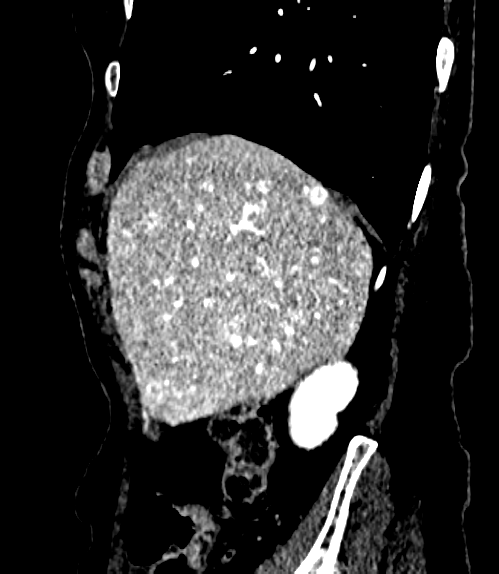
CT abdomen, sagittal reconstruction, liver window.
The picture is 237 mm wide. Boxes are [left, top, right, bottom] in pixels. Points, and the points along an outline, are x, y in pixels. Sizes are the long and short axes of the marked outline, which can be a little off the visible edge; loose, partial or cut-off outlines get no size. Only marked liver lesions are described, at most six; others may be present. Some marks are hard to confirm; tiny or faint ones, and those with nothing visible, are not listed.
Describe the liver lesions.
Round hyperattenuating lesion in the right hepatic lobe, subcapsular, about 10 x 9 mm.
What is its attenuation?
Its attenuation is about 225 HU; the adjacent liver is about 145 HU.
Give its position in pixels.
Its outline runs through 316,185 322,185 327,191 327,199 324,203 313,203 309,197 312,187.